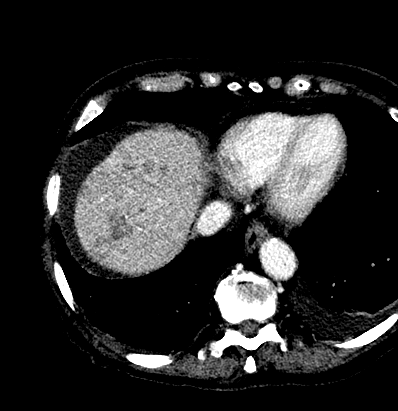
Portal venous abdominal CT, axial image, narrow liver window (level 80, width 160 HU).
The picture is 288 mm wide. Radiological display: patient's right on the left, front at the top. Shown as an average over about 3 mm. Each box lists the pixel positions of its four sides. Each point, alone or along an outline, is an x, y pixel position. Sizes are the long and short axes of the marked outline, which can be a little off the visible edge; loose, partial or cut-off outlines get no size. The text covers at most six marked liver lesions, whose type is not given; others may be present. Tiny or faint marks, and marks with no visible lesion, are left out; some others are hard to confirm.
Description: This slice shows at least two marked liver lesions. (1) Hypoattenuating lesion, 21 x 18 mm, in the right lobe, outline (114, 214) (123, 215) (130, 226) (131, 231) (120, 239) (109, 240) (107, 237) (107, 228) (109, 219). (2) Hypoattenuating lesion in the liver, at (163, 169). Lesion 1 is hypoattenuating to the liver parenchyma by about 25 HU (75 versus 100 HU).
Summary: Multiple liver lesions, up to 2.1 cm here.